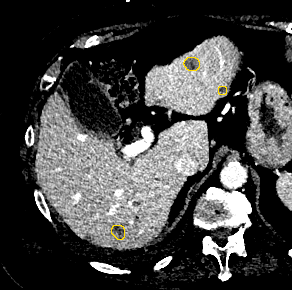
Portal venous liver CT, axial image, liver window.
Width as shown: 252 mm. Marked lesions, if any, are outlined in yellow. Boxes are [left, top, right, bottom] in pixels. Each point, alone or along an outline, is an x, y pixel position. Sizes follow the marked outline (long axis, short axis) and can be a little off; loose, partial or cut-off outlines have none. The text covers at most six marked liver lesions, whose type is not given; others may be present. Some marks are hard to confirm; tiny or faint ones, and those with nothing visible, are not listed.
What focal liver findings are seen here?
Three focal liver lesions are marked on this slice. (1) 1.3 x 1.0 cm hypoattenuating focal lesion in the left hepatic lobe, at (191, 63). (2) 1.2 x 1.0 cm poorly enhancing, hypoattenuating lesion in the right lobe, toward the back, at (118, 231). (3) 0.7 cm hypoattenuating lesion in the left liver lobe, at (222, 90). At this size, lesion 3 is too small to characterize.
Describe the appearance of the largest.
Lesion 1 is hypoattenuating to the liver parenchyma by about 60 HU (70 versus 130 HU). It is well defined.